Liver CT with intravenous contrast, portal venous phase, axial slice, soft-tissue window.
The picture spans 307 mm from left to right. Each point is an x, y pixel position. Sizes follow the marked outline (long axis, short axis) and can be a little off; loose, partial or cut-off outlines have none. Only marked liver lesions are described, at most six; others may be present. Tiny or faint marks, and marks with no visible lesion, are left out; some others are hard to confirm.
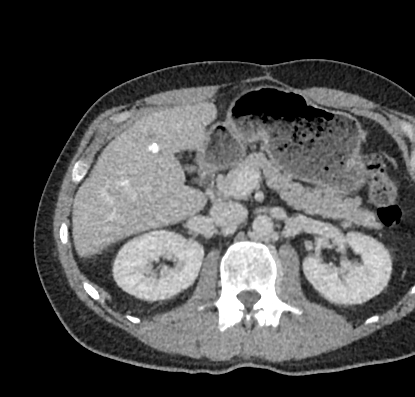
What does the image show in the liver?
This slice shows a markedly hyperattenuating focal lesion in the liver.
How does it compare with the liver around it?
A markedly hyperattenuating focus of over 300 HU lies within it.
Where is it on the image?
It lies at (153, 148).